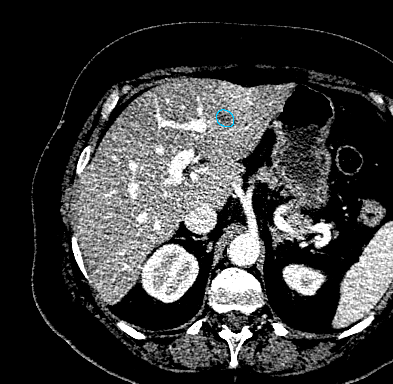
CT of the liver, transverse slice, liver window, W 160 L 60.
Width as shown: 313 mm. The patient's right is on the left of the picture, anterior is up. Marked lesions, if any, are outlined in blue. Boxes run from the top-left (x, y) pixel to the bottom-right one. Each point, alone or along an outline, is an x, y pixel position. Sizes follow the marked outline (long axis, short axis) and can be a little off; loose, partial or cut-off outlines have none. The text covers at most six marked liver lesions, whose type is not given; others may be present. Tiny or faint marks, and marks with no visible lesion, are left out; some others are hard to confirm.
- Findings: Hypoattenuating lesion in the left lobe, about 1.4 x 1.2 cm.
- Appearance: It is hypoattenuating to the liver parenchyma by about 35 HU (45 versus 80 HU).
- Impression: Hypoattenuating lesion in the left lobe, up to 1.4 cm here.